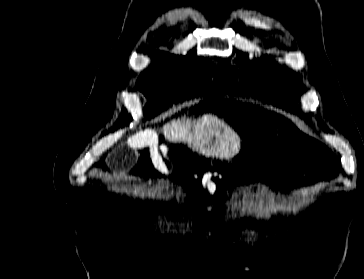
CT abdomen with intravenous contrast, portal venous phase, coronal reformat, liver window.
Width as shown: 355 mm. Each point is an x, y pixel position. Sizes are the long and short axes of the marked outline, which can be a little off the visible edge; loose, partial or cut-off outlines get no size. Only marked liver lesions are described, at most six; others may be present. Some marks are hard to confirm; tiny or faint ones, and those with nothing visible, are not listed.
- Findings: Hypoattenuating lesion in the left lobe.
- Appearance: Its attenuation is about 60 HU; the adjacent liver is about 80 HU.
- Position: It lies at (221, 131).
- Impression: Hypoattenuating lesion in the left lobe on this plane.